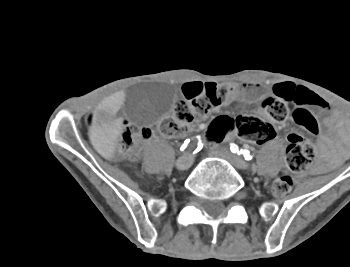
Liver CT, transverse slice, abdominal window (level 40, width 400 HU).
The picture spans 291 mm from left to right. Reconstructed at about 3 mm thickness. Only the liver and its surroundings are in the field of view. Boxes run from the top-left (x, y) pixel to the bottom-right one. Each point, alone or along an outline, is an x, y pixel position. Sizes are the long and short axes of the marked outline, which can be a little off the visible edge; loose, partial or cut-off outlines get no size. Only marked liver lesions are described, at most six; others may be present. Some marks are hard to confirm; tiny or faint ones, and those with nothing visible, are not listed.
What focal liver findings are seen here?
Round hypoattenuating focal lesion in the right hepatic lobe. It is larger on the slices above.
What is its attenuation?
It is hypoattenuating to the liver parenchyma by about 35 HU (60 versus 95 HU).
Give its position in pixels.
Location on the image: (103, 117).